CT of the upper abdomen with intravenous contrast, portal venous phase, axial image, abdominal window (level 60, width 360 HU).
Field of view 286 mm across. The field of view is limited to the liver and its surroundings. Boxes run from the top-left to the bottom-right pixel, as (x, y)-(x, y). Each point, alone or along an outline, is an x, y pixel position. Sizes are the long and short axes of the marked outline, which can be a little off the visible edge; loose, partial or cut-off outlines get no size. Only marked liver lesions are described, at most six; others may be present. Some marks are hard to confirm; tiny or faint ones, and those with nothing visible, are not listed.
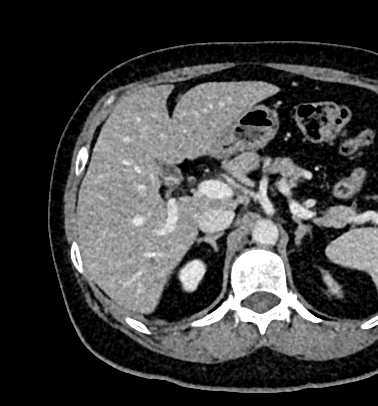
Description: There is a hypoattenuating focal lesion in the right lobe, posteriorly. This slice passes near its upper end. Position: (153, 260).
Impression: Hypoattenuating focal lesion in the right lobe.